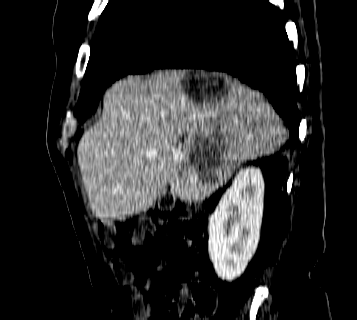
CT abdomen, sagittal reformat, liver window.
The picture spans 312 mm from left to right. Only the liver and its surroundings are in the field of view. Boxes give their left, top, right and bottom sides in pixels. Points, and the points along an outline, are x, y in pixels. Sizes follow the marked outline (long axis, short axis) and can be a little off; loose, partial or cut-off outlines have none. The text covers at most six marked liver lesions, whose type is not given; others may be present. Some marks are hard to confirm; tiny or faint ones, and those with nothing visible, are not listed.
Findings: This plane shows two marked liver lesions. (1) Hypoattenuating mass, 5.0 x 3.2 cm, in the right hepatic lobe, outline (216, 129) (226, 137) (228, 148) (224, 154) (223, 168) (216, 171) (218, 179) (215, 185) (203, 185) (196, 171) (192, 168) (188, 168) (186, 163) (193, 140) (197, 134) (209, 134) (210, 131) (215, 131). (2) Hypoattenuating lesion, 4.4 x 3.5 cm, in the right lobe, subcapsular, outline (189, 69) (200, 69) (201, 71) (210, 71) (211, 74) (220, 74) (220, 76) (225, 80) (228, 89) (224, 102) (221, 102) (220, 105) (207, 105) (206, 102) (203, 102) (202, 105) (194, 105) (193, 102) (190, 102) (180, 88) (180, 80) (184, 76) (185, 71) (188, 71). Lesion 1 is hypoattenuating to the liver parenchyma by about 35 HU (65 versus 100 HU).
Impression: Two liver lesions in the right lobe, the largest 5.0 cm on this plane.